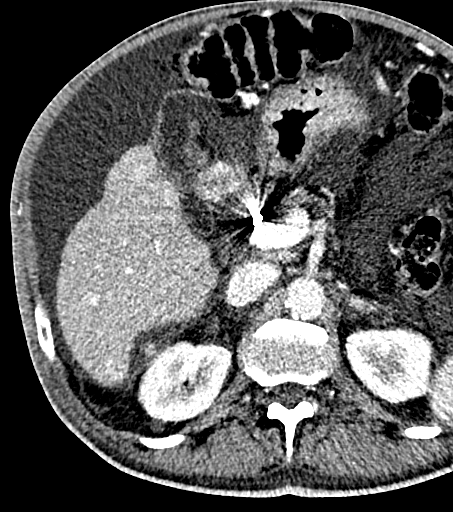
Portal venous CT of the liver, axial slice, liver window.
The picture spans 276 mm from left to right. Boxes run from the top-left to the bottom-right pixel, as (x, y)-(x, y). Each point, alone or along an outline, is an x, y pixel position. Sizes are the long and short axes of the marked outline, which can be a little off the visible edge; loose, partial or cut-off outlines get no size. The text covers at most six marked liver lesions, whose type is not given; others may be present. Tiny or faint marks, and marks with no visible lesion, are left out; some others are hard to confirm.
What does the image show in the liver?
This slice shows a hyperattenuating lesion in the right lobe, about 0.6 cm. It is too small to characterize.
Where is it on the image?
Its bounding box is (88, 295)-(96, 303).